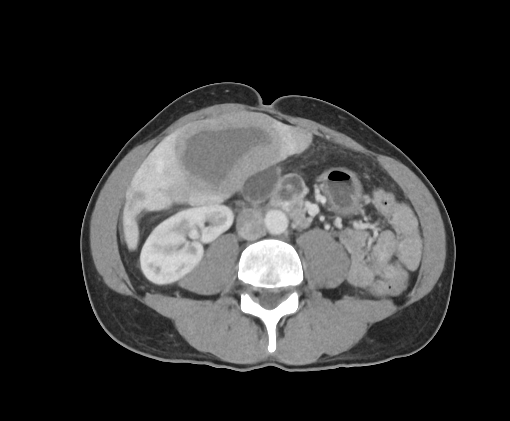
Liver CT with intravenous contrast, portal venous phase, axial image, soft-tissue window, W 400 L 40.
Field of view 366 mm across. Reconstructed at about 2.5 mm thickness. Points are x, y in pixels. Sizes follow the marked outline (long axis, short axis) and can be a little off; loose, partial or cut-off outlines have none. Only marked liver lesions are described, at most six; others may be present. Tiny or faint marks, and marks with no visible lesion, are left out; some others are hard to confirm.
- Findings: This slice shows two marked liver lesions. (1) Large hypoattenuating, poorly enhancing lesion in the liver, at (209, 156). (2) Lesion in the right hepatic lobe, at (137, 196). It is larger on the slices above.
- Appearance: Lesion 1 measures about 45 HU against about 100 HU in the liver around it.
- Impression: Multiple liver lesions.